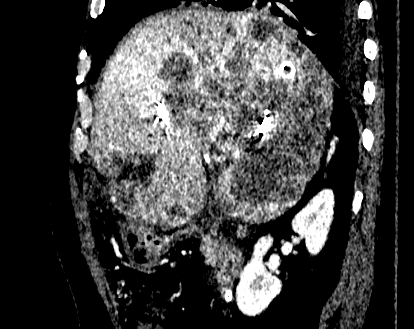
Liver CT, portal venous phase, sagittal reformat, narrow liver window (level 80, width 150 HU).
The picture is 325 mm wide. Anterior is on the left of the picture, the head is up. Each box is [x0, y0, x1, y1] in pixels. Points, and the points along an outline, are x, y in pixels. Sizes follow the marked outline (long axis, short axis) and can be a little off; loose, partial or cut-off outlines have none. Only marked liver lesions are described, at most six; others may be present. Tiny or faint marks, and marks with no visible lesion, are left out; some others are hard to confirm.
Description: Three marked liver lesions are seen on this plane. (1) Large lobulated heterogeneous mass, mainly in the right lobe, subcapsular, at (278, 117). (2) 17 x 15 mm round poorly enhancing, hypoattenuating lesion in the liver, outline 120,190 133,191 135,202 131,208 124,209 117,202 117,196. (3) 14 x 12 mm poorly enhancing, hypoattenuating focal lesion in the liver, outline 172,205 176,205 183,211 184,214 182,217 174,219 169,218 167,214 167,209. Lesion 1 is heterogeneous, ranging from about 30 to 130 HU. It may consist of adjoining lesions. A markedly hyperattenuating focus of over 1000 HU lies within it at (265, 125).
IMPRESSION: Three liver lesions on this plane.